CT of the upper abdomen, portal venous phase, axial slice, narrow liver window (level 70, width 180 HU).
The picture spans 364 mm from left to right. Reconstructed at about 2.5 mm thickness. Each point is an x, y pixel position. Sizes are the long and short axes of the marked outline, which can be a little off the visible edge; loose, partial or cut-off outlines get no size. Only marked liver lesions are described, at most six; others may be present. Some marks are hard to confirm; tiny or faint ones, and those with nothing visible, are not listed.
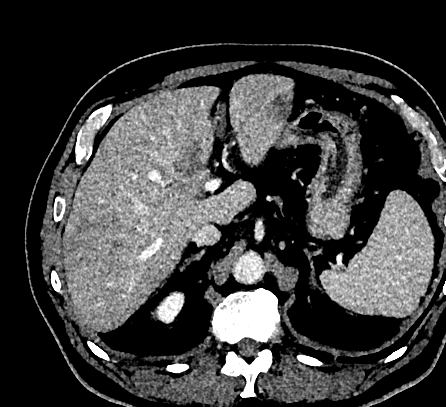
FINDINGS: Two focal liver lesions are marked on this slice. (1) Hypoattenuating mass in the liver, at (192, 164). This slice passes near its lower end. (2) Round poorly enhancing, hypoattenuating lesion, 2.1 x 1.8 cm, in the left hepatic lobe, abutting the liver capsule, at (280, 109). Lesion 1 measures about 60 HU against about 85 HU in the liver around it.
IMPRESSION: Two liver lesions on this slice.